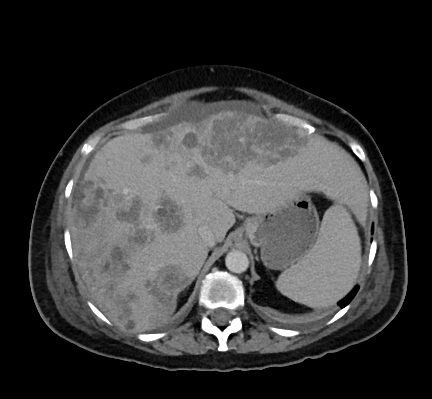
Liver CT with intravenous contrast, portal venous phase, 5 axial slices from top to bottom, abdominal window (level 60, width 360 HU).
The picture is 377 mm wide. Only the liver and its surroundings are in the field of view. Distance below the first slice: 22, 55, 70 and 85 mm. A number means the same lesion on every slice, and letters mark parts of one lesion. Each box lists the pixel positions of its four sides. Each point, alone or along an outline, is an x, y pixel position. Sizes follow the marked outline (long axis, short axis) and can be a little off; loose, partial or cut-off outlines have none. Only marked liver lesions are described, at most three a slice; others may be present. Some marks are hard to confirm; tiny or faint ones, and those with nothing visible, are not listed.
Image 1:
There are six marked areas on this slice; they are parts of two liver lesions. (1a) Large hypoattenuating part in the right liver lobe, at (103, 268). (1b) Large hypoattenuating, poorly enhancing part, mostly in the left hepatic lobe, at (234, 138). (2) 44 x 32 mm hypoattenuating, poorly enhancing lesion mainly in the right lobe, abutting the liver capsule, within left=145, top=265, right=190, bottom=313. Part 1a measures about 50 HU against about 75 HU in the liver around it. It may consist of adjoining lesions.
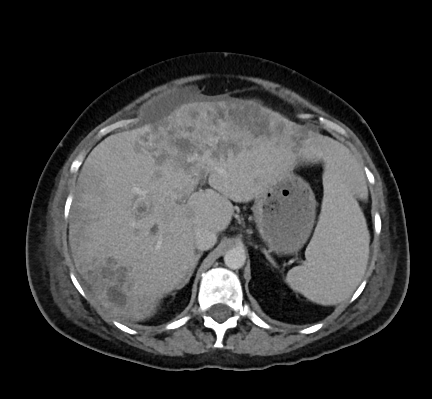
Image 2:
There are at least eight marked areas on this slice; they are parts of at least four liver lesions. (1a) Large hypoattenuating part in the liver, at (168, 138). (1b) Large lobulated poorly enhancing, hypoattenuating part, in the left liver lobe, at (247, 117). (1c) Ovoid poorly enhancing, hypoattenuating part, 58 x 38 mm, in the right liver lobe, posteriorly, within left=77, top=257, right=132, bottom=309. Part 1a measures about 60 HU against about 85 HU in the liver around it. Its outline is notched, as when neighboring lesions touch.
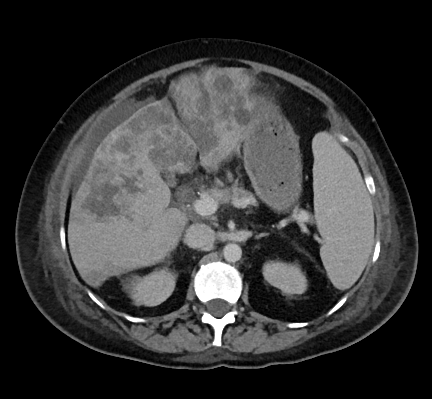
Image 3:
This slice shows at least two marked areas that join into one lesion outside it. (1a) Large hypoattenuating, poorly enhancing part, in the liver, at (107, 192). (1b) Ovoid hypoattenuating part, 17 x 13 mm, in the right liver lobe, posteriorly, within left=85, top=271, right=103, bottom=284. Part 1a measures about 45 HU against about 75 HU in the liver around it. It may consist of adjoining lesions.
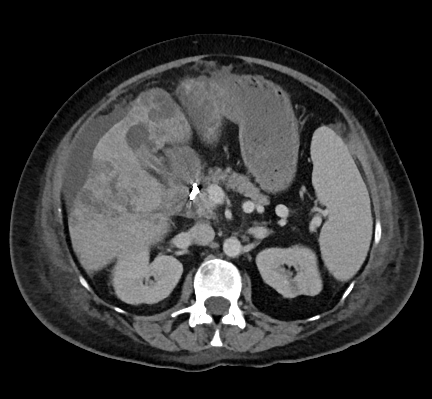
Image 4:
One marked liver lesion appears as at least three separate parts on this slice. (1a) Large hypoattenuating part, in the right hepatic lobe, at (105, 194). (1b) Lobulated hypoattenuating part, in the liver, at (162, 112). (1c) Lobulated hypoattenuating part in the left lobe, at (202, 108). Part 1a's attenuation is about 55 HU; the adjacent liver is about 75 HU. Its outline is notched, as when neighboring lesions touch.
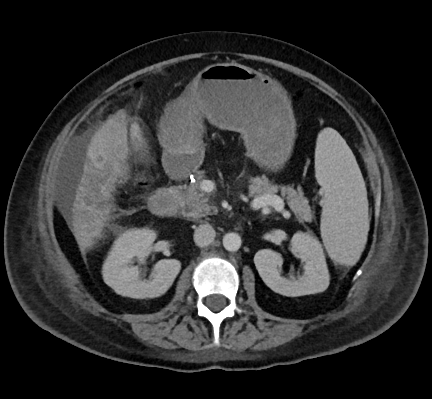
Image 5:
(1) Large slightly hypoattenuating mass lesion in the right lobe. It is larger on the slices above. It is hypoattenuating to the liver parenchyma by about 15 HU (50 versus 65 HU). It lies at (96, 187).
Impression: Marked liver lesions in both lobes; areas that are separate on one slice join above or below it.